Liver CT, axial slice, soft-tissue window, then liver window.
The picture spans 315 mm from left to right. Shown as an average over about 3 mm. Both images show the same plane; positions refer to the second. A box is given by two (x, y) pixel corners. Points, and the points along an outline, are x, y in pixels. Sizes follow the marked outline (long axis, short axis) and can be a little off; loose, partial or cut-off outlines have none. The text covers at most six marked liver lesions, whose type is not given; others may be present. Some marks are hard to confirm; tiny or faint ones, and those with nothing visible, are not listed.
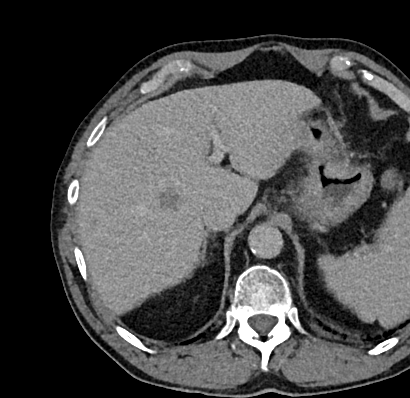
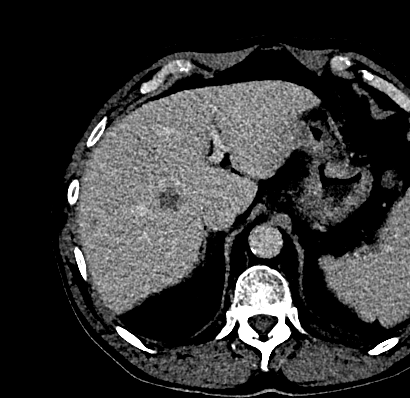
FINDINGS: Hypoattenuating lesion in the right liver lobe, about 19 by 17 mm. It measures about 50 HU against about 90 HU in the liver around it. Its bounding box is (158, 188)-(180, 210).
Conclusion: Hypoattenuating lesion, 1.9 cm, in the right liver lobe.